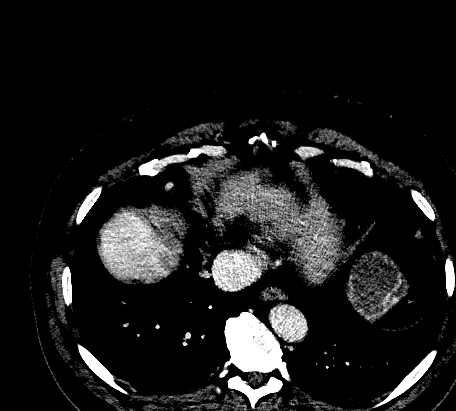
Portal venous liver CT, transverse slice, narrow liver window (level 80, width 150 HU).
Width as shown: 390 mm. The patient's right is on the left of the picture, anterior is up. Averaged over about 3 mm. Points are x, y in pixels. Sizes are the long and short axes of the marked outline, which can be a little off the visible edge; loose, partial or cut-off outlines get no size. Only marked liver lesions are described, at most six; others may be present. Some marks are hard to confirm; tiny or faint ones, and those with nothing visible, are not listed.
FINDINGS: This slice shows a lobulated hypoattenuating lesion in the liver. It measures about 60 HU against about 95 HU in the liver around it. It may consist of adjoining lesions. Position: (173, 234).
Impression: Lobulated hypoattenuating lesion in the liver on this slice.